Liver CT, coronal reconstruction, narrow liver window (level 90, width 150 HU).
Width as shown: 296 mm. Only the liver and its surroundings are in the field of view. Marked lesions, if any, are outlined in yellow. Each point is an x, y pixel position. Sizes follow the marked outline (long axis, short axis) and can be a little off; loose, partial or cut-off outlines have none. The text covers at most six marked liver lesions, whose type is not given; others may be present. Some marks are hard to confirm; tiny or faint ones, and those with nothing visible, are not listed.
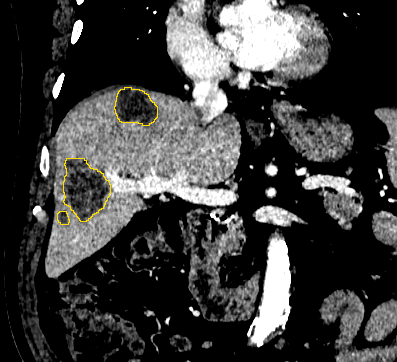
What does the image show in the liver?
There are three marked areas on this plane; they are parts of two liver lesions. (1a) 4.8 x 3.5 cm hypoattenuating part in the right lobe, at (86, 190). (2) 3.3 x 2.7 cm hypoattenuating mass lesion in the right hepatic lobe, at (132, 105). (1b) Hypoattenuating part, 1.0 x 0.8 cm, in the right hepatic lobe, at (62, 216).
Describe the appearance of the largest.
Part 1a measures about 45 HU against about 100 HU in the liver around it.